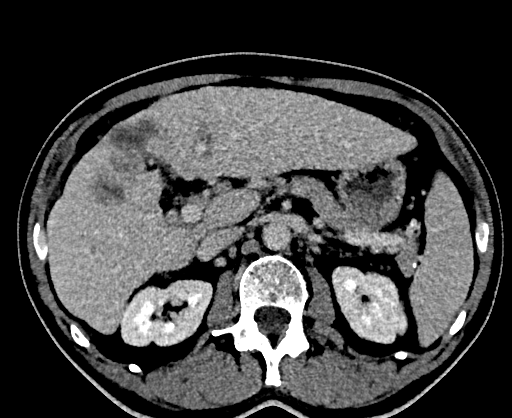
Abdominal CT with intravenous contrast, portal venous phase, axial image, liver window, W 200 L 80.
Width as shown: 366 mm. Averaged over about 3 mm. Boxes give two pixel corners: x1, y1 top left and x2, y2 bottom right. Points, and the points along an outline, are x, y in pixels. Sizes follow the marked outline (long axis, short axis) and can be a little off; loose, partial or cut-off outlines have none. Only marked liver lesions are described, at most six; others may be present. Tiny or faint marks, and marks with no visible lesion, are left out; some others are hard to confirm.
FINDINGS: This slice shows two marked areas that join into one lesion outside it. (1a) Poorly enhancing, hypoattenuating part in the right liver lobe, anteriorly, at (129, 140). It is larger on the slices above. (1b) Hypoattenuating part in the right hepatic lobe, at (106, 188). This slice passes near its lower end. Part 1a is hypoattenuating to the liver parenchyma by about 40 HU (55 versus 95 HU).